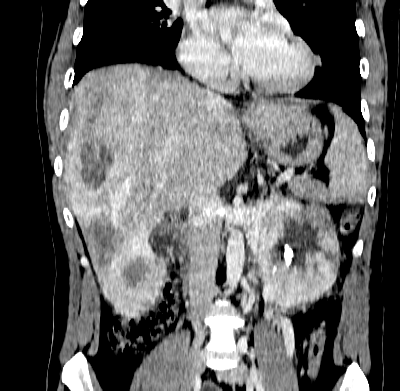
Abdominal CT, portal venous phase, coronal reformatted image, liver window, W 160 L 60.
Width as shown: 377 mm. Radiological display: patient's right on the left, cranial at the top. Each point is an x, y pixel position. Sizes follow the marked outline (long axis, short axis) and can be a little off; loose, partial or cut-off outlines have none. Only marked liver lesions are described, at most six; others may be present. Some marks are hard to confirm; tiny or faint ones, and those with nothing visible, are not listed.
Three marked liver lesions are seen on this plane. (1) Large lesion in the right hepatic lobe, at (94, 127). (2) 49 by 30 mm hypoattenuating, poorly enhancing lesion in the right liver lobe, at (104, 240). (3) 30 by 22 mm oval poorly enhancing, hypoattenuating lesion in the right liver lobe, at (135, 271).